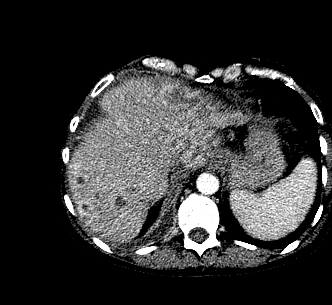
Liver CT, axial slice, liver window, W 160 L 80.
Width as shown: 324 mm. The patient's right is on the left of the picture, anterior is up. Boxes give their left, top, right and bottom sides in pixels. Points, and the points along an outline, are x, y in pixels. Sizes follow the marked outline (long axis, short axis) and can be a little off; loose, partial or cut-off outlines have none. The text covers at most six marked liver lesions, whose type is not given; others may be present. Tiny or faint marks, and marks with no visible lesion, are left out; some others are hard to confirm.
{"findings": "Four marked liver lesions are seen on this slice. (1) Mildly hypoattenuating lesion in the left lobe, at (177, 95). This slice passes near its upper end. (2) Hypoattenuating focal lesion, 11 x 11 mm, in the right liver lobe, toward the back, within left=115, top=197, right=125, bottom=207. (3) 8 mm hypoattenuating lesion in the right lobe, within left=77, top=177, right=83, bottom=183. (4) Hypoattenuating lesion, 7 mm, in the right lobe, toward the back, within left=82, top=204, right=87, bottom=210. At this size, lesions 3 and 4 are too small to characterize.", "appearance": "Lesion 1 measures about 65 HU against about 80 HU in the liver around it.", "impression": "Four liver lesions in both lobes on this slice. All are hypoattenuating to the liver."}